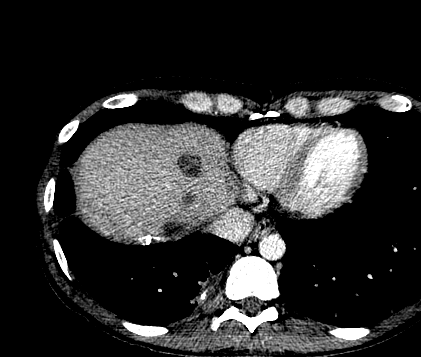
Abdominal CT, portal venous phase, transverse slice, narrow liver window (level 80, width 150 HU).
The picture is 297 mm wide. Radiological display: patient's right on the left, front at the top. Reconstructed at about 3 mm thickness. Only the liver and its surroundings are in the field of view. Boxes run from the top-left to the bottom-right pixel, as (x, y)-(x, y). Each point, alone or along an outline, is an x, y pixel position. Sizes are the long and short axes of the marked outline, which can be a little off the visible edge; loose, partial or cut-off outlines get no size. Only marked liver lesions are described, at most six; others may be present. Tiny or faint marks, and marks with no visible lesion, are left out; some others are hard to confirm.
On this image: This slice shows three marked liver lesions. (1) Poorly enhancing, hypoattenuating lesion, 20 x 16 mm, in the liver, within (177, 153)-(201, 176). (2) Oval hypoattenuating lesion, 18 x 13 mm, in the liver, abutting the liver capsule, within (163, 220)-(187, 237). (3) 9 mm hypoattenuating lesion in the liver, within (183, 193)-(194, 203). At this size, lesion 3 is too small to characterize. Lesion 1 is hypoattenuating to the liver parenchyma by about 45 HU (45 versus 90 HU).
IMPRESSION: Multiple liver lesions, up to 2.0 cm here. All are hypoattenuating to the liver.